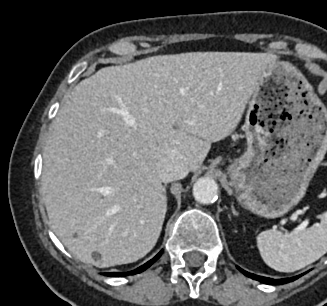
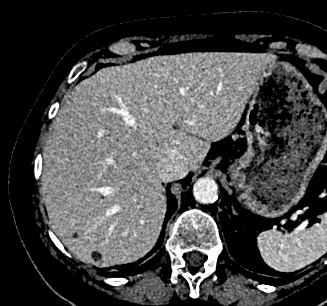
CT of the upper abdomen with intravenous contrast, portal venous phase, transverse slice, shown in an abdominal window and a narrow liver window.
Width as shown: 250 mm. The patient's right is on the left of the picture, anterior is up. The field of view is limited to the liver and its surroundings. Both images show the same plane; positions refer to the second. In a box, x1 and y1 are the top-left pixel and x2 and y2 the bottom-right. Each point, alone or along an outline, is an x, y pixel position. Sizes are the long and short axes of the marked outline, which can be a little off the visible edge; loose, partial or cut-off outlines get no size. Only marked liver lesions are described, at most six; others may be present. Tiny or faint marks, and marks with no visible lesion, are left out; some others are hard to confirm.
Two marked liver lesions are seen on this slice. (1) Hypoattenuating lesion, 9 x 7 mm, in the right lobe, toward the back, within x1=92 y1=252 x2=101 y2=261. (2) Hypoattenuating lesion, 5 mm, in the right lobe, posteriorly, within x1=72 y1=232 x2=78 y2=237. Lesion 2 is too small to characterize.